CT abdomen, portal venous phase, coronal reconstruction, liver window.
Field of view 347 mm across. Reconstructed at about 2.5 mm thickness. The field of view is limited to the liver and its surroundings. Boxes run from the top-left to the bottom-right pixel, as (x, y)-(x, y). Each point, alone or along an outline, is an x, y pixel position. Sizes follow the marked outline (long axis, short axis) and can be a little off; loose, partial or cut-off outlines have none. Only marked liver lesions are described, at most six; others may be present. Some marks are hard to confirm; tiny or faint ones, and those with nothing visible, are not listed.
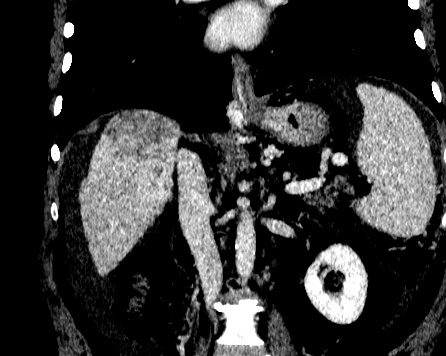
- Findings: Oval hypoattenuating lesion in the right liver lobe, about 52 x 37 mm.
- Appearance: It is hypoattenuating to the liver parenchyma by about 30 HU (90 versus 120 HU).
- Position: (129, 112) (156, 114) (157, 116) (165, 118) (169, 123) (172, 134) (171, 137) (167, 140) (158, 159) (138, 159) (134, 156) (114, 156) (113, 149) (110, 140) (107, 137) (106, 131) (120, 114).
- Impression: Oval hypoattenuating lesion, 5.2 cm, in the right liver lobe.